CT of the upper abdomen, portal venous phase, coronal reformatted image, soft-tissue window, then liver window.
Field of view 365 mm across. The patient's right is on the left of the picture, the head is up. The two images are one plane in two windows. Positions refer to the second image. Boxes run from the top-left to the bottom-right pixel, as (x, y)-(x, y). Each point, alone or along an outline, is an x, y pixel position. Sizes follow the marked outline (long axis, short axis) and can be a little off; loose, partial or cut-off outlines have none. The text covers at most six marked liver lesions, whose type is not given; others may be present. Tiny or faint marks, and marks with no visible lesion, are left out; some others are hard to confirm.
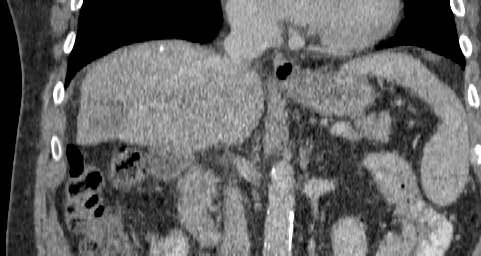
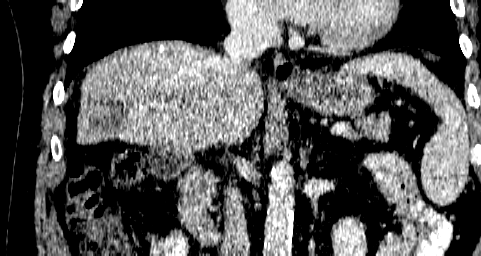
Description: A round hypoattenuating mass lesion is seen in the right lobe; it measures about 33 by 31 mm on this plane. Its attenuation is about 45 HU; the adjacent liver is about 70 HU. Outline: (95, 98) (118, 98) (119, 100) (122, 100) (125, 107) (127, 108) (127, 115) (125, 123) (123, 124) (122, 128) (119, 129) (119, 131) (115, 131) (114, 134) (102, 134) (101, 131) (92, 131) (92, 129) (89, 128) (87, 123) (87, 113) (91, 100) (94, 100).
Summary: Round hypoattenuating mass lesion, 3.3 cm, in the right lobe.